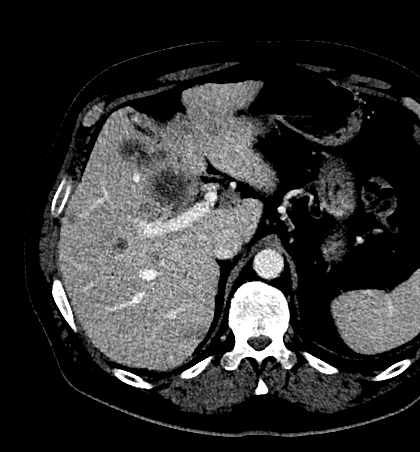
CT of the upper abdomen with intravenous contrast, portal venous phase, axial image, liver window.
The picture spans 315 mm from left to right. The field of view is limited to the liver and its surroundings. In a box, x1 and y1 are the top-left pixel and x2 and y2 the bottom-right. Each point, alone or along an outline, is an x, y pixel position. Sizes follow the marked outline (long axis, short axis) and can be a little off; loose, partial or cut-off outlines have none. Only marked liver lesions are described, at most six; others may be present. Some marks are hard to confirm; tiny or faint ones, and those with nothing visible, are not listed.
Description: This slice shows at least three marked liver lesions. (1) Hypoattenuating lesion, 69 by 45 mm overall, in the liver, outline 126,139 137,139 150,148 165,150 168,164 192,175 195,190 188,204 181,211 170,213 154,208 146,212 141,209 142,205 149,201 144,188 146,174 121,157 119,147. (2) Hypoattenuating focal lesion, 11 by 10 mm, in the right lobe, within x1=113 y1=238 x2=126 y2=251. (3) 7 mm hypoattenuating lesion in the right liver lobe, within x1=67 y1=215 x2=76 y2=222. At this size, lesion 3 is too small to characterize. Lesion 1 measures about 65 HU against about 105 HU in the liver around it. It is partially enhancing, ranging from about 35 to 100 HU. It could be a cluster of lesions or two adjacent lesions that have merged.
IMPRESSION: Multiple liver lesions, up to 6.9 cm here. All are hypoattenuating to the liver.